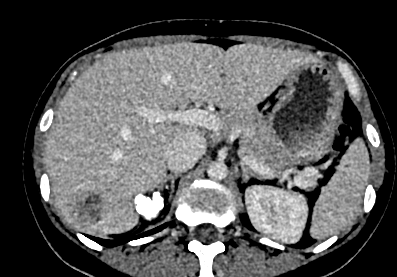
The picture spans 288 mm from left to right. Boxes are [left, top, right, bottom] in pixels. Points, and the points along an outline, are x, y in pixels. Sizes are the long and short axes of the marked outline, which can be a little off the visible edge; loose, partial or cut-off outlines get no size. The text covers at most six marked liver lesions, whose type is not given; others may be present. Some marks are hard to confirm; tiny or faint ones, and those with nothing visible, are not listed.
CT abdomen with intravenous contrast, portal venous phase, axial slice, liver window, W 180 L 80.
On this image: A round hypoattenuating lesion is seen in the right hepatic lobe, toward the back; it measures about 2.7 x 2.4 cm on this slice. It measures about 65 HU against about 95 HU in the liver around it. Location on the image: [72, 191, 104, 225].
IMPRESSION: Round hypoattenuating lesion, 2.7 cm, in the right hepatic lobe.